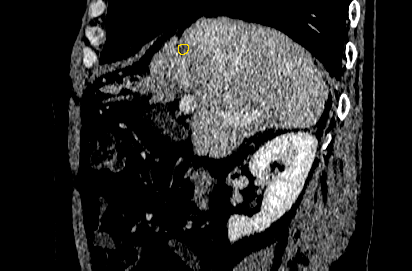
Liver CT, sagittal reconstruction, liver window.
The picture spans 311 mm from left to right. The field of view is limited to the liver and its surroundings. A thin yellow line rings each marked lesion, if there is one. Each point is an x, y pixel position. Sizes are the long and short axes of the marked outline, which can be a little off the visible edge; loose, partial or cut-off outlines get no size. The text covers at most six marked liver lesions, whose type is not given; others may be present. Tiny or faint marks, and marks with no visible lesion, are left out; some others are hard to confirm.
On this image: There is a hypoattenuating lesion in the liver, measuring about 8 mm. At this size it is too small to characterize.
IMPRESSION: Hypoattenuating lesion, 8 mm, in the liver.